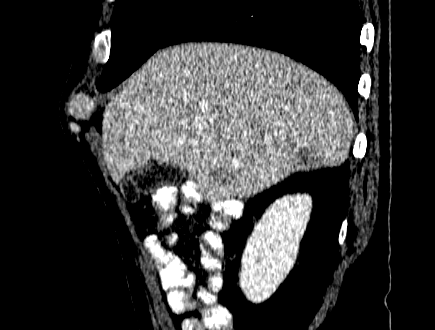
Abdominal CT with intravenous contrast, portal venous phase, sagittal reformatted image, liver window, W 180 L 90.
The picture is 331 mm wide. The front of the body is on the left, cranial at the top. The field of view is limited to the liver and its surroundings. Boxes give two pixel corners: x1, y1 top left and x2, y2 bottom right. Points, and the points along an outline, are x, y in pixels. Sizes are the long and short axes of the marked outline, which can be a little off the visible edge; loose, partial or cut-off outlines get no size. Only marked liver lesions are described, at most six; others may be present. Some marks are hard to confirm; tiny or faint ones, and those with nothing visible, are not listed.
Description: Two marked liver lesions are seen on this plane. (1) Hypoattenuating lesion in the right hepatic lobe, posteriorly, at (307, 157). (2) Oval hypoattenuating lesion, 1.5 x 1.1 cm, in the right hepatic lobe, within x1=211 y1=169 x2=228 y2=184. Lesion 1 measures about 75 HU against about 105 HU in the liver around it.
Impression: Multiple liver lesions in the right lobe.